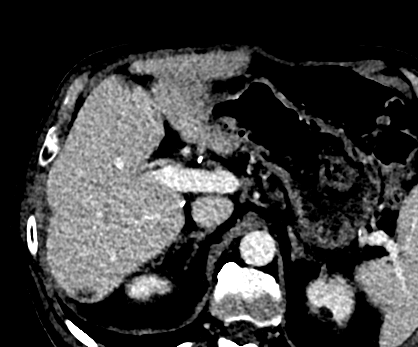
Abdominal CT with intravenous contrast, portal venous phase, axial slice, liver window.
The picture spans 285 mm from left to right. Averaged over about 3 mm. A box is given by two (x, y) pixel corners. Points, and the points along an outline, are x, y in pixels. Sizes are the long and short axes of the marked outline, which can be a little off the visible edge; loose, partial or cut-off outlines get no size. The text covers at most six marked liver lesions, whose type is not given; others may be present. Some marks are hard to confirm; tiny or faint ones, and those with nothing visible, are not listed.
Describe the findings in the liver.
This slice shows an ovoid hypoattenuating, poorly enhancing lesion in the right hepatic lobe, posteriorly, subcapsular, about 14 by 10 mm.
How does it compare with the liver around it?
Its attenuation is about 55 HU; the adjacent liver is about 120 HU.
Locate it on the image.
Outline: (84, 287) (87, 287) (95, 292) (93, 298) (89, 300) (82, 300) (76, 296) (76, 292).